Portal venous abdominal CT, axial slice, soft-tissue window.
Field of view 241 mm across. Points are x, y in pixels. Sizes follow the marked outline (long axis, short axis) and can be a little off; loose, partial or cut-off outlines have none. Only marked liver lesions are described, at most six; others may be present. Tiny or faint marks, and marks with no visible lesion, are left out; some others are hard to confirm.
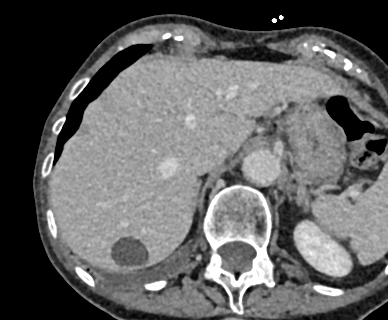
There is a hypoattenuating lesion in the right hepatic lobe, posteriorly, measuring about 22 by 19 mm. Its attenuation is about 10 HU; the adjacent liver is about 105 HU. It is well circumscribed.